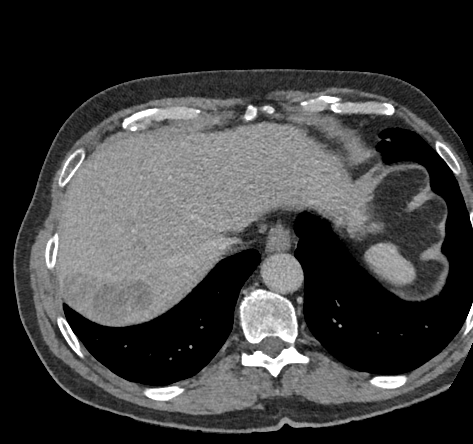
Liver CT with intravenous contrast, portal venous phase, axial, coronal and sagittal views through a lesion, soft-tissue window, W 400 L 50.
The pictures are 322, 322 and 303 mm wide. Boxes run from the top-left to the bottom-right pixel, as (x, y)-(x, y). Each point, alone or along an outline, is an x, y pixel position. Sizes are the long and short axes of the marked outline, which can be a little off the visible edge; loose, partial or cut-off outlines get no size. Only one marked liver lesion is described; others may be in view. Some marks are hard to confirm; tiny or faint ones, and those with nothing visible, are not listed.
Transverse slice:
There is a lobulated hypoattenuating lesion in the right liver lobe, measuring about 6.2 x 2.6 cm overall. It is hypoattenuating to the liver parenchyma by about 30 HU (55 versus 85 HU). Its outline is notched, as when neighboring lesions touch. Its bounding box is (63, 273)-(152, 320).
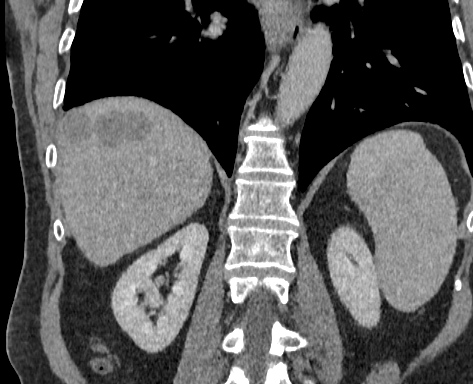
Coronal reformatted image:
6.1 x 2.6 cm overall. Location on the image: (63, 110)-(151, 147).
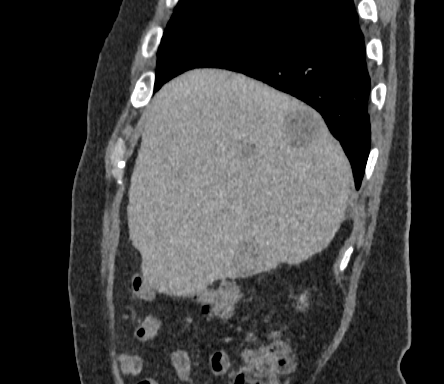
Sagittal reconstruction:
2.8 x 2.6 cm. Location on the image: (283, 109)-(321, 147).
IMPRESSION: The lesion is 6.1 x 3.3 x 2.7 cm in extent (transverse x anteroposterior x craniocaudal), about 21 mL.